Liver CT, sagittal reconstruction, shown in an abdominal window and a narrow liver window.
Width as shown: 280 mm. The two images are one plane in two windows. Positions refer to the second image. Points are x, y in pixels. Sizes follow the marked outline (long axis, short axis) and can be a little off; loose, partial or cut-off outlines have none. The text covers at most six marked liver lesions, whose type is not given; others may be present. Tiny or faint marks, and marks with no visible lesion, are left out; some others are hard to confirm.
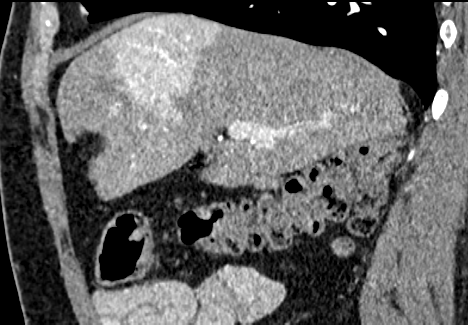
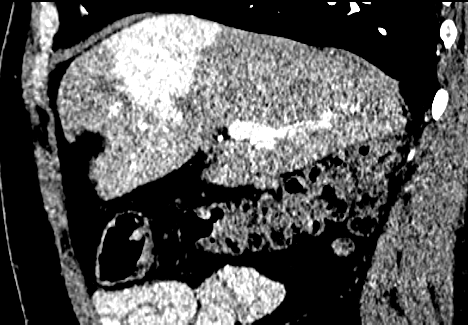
Description: Lobulated hyperattenuating mass lesion in the liver, abutting the liver capsule, about 69 x 62 mm overall. It is hyperattenuating to the liver parenchyma by about 80 HU (165 versus 85 HU). It is heterogeneous, ranging from about 130 to 210 HU. It could be a cluster of lesions or two adjacent lesions that have merged. It lies at (154, 57).
Conclusion: Lobulated hyperattenuating mass lesion in the liver, up to 6.9 cm here.